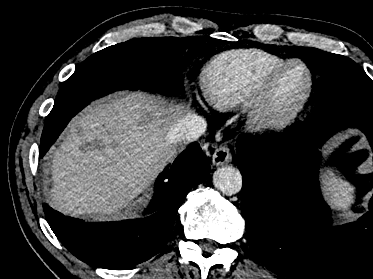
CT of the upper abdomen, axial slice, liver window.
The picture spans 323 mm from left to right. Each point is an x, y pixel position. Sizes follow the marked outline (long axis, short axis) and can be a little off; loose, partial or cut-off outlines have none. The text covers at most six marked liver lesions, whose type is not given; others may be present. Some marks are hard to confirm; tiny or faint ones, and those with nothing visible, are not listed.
- Findings: At least two marked liver lesions are seen on this slice. (1) Hypoattenuating focal lesion, 2.1 x 0.9 cm, in the right liver lobe, at (96, 144). (2) Faintly hypoattenuating lesion, in the liver, at (147, 117).
- Appearance: Lesion 1 is hypoattenuating to the liver parenchyma by about 25 HU (60 versus 85 HU).
- Impression: Multiple liver lesions.